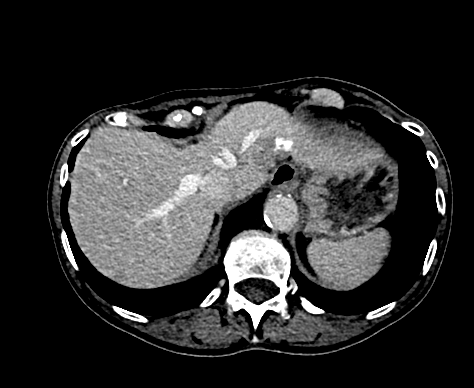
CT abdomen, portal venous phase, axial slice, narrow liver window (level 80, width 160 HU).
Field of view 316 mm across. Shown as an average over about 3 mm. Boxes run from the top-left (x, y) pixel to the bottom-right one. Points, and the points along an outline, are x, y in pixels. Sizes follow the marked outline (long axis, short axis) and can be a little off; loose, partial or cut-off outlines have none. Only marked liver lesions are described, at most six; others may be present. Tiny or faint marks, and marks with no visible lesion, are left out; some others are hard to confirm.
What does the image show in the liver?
Ovoid heterogeneous lesion in the liver, about 2.5 x 1.8 cm.
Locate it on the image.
Location on the image: (254, 139) to (289, 166).